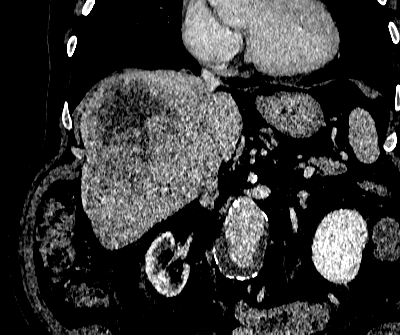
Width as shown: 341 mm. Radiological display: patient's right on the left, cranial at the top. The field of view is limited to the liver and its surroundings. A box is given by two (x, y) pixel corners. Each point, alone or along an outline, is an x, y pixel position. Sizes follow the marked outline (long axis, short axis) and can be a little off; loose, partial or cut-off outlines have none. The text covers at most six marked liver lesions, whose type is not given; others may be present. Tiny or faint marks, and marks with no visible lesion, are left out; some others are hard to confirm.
Portal venous liver CT, coronal reconstruction, liver window.
Description: Large lobulated hypoattenuating mass lesion in the right hepatic lobe. It measures about 60 HU against about 95 HU in the liver around it. It enhances only in part, measuring from about 15 to 100 HU. Its outline is notched, as when neighboring lesions touch. Position: (128, 116).
Conclusion: Large lobulated hypoattenuating mass lesion in the right hepatic lobe on this plane.